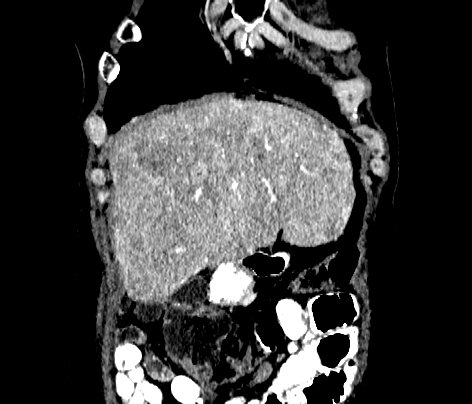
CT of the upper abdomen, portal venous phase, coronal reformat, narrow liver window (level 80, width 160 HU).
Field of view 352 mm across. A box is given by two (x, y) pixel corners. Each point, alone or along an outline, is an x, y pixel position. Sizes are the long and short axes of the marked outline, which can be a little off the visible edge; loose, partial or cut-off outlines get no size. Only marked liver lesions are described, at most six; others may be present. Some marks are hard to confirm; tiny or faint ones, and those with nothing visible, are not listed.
FINDINGS: This plane shows at least three marked liver lesions. (1) Lobulated faintly hypoattenuating lesion in the liver, at (156, 160). (2) Hypoattenuating lesion, in the left hepatic lobe, at (327, 173). (3) 6 mm hypoattenuating lesion in the left lobe, within (257, 153)-(263, 160). Lesion 3 is too small to characterize. Lesion 1's attenuation is about 85 HU; the adjacent liver is about 100 HU. Its outline is notched, as when neighboring lesions touch.
IMPRESSION: Multiple liver lesions. All are hypoattenuating to the liver.